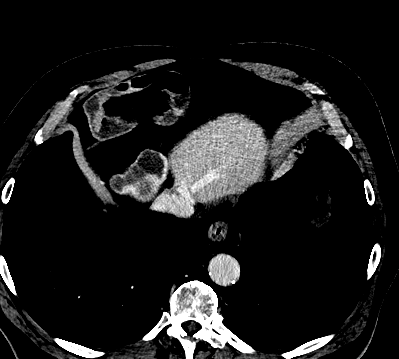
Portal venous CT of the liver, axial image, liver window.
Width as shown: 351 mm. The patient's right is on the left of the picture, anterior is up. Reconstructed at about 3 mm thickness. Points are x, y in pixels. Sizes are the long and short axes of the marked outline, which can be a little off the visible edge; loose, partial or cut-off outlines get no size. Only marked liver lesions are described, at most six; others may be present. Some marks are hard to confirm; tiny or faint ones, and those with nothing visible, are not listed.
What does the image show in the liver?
Hypoattenuating mass in the liver, abutting the liver capsule, about 5.0 x 2.8 cm overall.
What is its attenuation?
Its attenuation is about 50 HU; the adjacent liver is about 125 HU. It is partially enhancing, ranging from about 25 to 95 HU. It could be a cluster of lesions or two adjacent lesions that have merged.